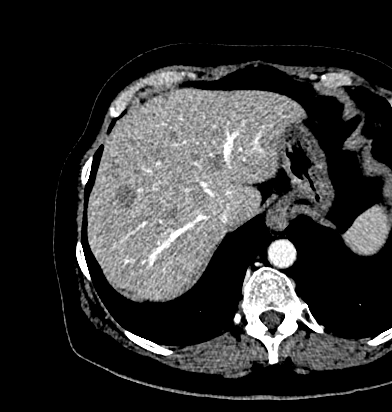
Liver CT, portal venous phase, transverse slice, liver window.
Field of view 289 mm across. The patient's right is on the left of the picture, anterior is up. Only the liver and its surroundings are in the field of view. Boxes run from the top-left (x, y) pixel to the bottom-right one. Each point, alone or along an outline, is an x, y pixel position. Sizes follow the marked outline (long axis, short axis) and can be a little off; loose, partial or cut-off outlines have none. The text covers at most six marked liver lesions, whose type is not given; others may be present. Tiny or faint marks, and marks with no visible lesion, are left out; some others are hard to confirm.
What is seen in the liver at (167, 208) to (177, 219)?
Hypoattenuating lesion in the right lobe, about 9 mm.
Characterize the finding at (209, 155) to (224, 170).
Hypoattenuating lesion in the liver, about 12 by 11 mm. Its attenuation is about 65 HU; the adjacent liver is about 90 HU.
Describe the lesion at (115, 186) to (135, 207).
Hypoattenuating lesion in the right hepatic lobe, about 17 by 16 mm. Its attenuation is about 60 HU; the adjacent liver is about 90 HU.